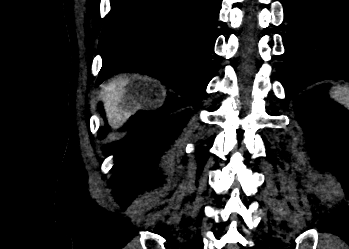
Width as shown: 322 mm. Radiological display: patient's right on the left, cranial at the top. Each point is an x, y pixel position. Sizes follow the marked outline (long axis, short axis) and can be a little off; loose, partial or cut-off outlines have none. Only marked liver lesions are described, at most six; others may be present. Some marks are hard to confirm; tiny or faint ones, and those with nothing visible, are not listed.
CT of the upper abdomen, portal venous phase, coronal reconstruction, liver window, W 200 L 100.
On this image: There is an ovoid mass in the right lobe, subcapsular, measuring about 44 by 32 mm.
Conclusion: Ovoid mass, 4.4 cm, in the right lobe.